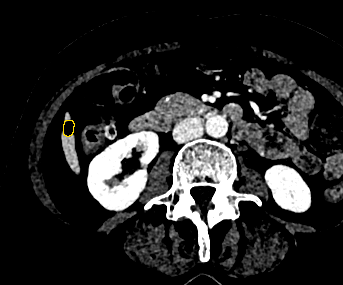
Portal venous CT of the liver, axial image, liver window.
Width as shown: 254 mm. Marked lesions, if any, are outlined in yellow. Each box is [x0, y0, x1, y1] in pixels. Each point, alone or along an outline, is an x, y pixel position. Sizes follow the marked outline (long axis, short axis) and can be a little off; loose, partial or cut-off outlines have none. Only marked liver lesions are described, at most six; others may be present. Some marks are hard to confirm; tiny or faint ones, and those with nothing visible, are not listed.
On this image: Lesion in the right hepatic lobe, about 11 x 7 mm.
Summary: Lesion, 1.1 cm, in the right hepatic lobe.